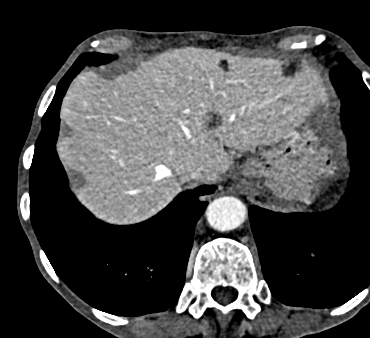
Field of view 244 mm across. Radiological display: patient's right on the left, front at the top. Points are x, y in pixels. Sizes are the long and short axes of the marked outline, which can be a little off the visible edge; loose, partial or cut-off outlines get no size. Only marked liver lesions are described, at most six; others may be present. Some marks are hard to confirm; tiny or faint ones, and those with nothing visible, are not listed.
CT of the upper abdomen, portal venous phase, axial image, liver window.
Description: This slice shows at least three marked liver lesions. (1) Ovoid hypoattenuating lesion, 1.4 x 1.0 cm, in the left lobe, at (293, 66). (2) Rounded hypoattenuating, poorly enhancing lesion, 1.1 x 1.0 cm, in the left hepatic lobe, at (214, 120). (3) 0.8 x 0.6 cm hypoattenuating focal lesion in the left hepatic lobe, at (223, 64). At this size, lesion 3 is too small to characterize. Lesion 1 is hypoattenuating to the liver parenchyma by about 85 HU (35 versus 120 HU).
IMPRESSION: Multiple liver lesions in the left lobe, up to 1.4 cm here. All are hypoattenuating to the liver.